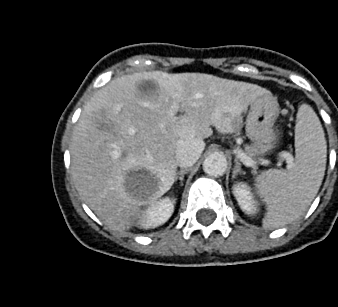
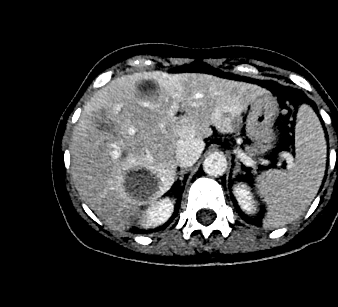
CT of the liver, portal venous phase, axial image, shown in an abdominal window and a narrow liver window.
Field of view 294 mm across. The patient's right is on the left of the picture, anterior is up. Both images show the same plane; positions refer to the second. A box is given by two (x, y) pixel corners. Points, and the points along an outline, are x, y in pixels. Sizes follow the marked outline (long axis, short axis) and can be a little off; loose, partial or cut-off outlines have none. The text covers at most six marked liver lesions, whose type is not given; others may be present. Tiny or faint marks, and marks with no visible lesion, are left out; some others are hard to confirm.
On this image: Five marked liver lesions are seen on this slice. (1) 42 by 37 mm hypoattenuating lesion mostly in the right hepatic lobe, outline (143, 160) (152, 160) (157, 162) (165, 172) (168, 182) (166, 189) (159, 196) (149, 198) (144, 201) (139, 201) (131, 197) (123, 189) (121, 184) (121, 176) (129, 164) (135, 161). (2) Rounded poorly enhancing, hypoattenuating focal lesion, 21 by 19 mm, in the liver, outline (142, 80) (152, 80) (156, 83) (158, 88) (157, 91) (158, 94) (154, 100) (146, 100) (141, 98) (138, 95) (137, 84). (3) Hypoattenuating focal lesion in the right lobe, at (103, 123). This slice passes near its upper end. (4) Lesion, in the liver, at (229, 121). (5) Hyperattenuating lesion in the liver, at (187, 134). Lesion 1 measures about 55 HU against about 100 HU in the liver around it. It enhances only in part, measuring from about 30 to 130 HU.
Impression: Five liver lesions, the largest 4.2 cm on this slice.